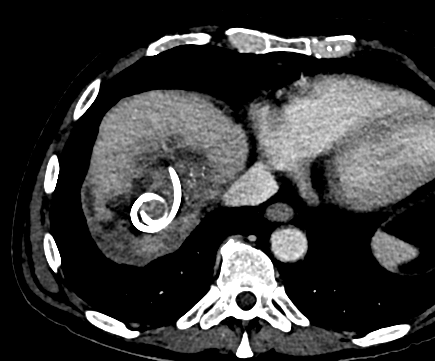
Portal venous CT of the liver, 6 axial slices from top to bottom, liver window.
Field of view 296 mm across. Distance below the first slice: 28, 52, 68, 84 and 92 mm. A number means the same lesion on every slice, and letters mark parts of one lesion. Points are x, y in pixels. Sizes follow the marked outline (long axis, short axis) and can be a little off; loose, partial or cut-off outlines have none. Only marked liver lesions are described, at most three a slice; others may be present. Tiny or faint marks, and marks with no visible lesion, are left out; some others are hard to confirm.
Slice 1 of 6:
(1) Large heterogeneous lesion mainly in the right lobe. It may consist of adjoining lesions. A markedly hyperattenuating focus of over 1000 HU lies within it. Position: (161, 171).
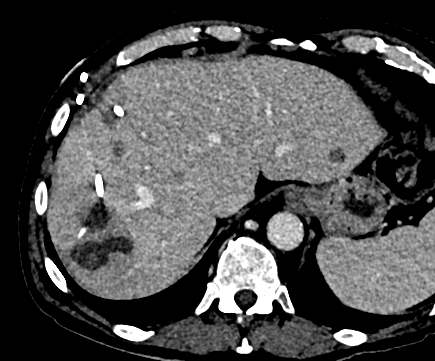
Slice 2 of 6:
There are at least five marked areas on this slice; they are parts of at least four liver lesions. (1a) Hypoattenuating part, 46 x 38 mm overall, in the right liver lobe, posteriorly, at (104, 241). (2) 12 x 10 mm round hypoattenuating lesion in the left liver lobe, at (337, 155). (3) Hypoattenuating lesion in the right liver lobe, anteriorly, at (110, 118). This slice passes near its upper end. Part 1a's attenuation is about 35 HU; the adjacent liver is about 105 HU. It enhances only in part, measuring from about 15 to 90 HU.
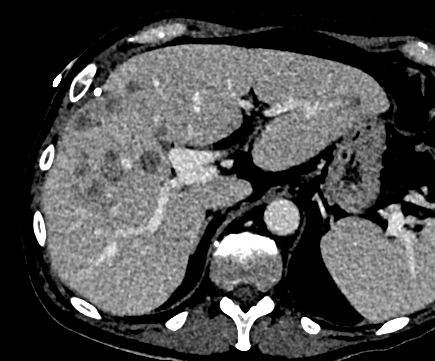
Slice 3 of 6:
This slice shows seven marked areas, which belong to four liver lesions. (4a) Lobulated hypoattenuating part in the right lobe, at (91, 184). This slice passes near its upper end. (4b) Rounded hypoattenuating part, in the right lobe, at (149, 161). This slice passes near its upper end. (3a) Hypoattenuating part, 14 x 11 mm, in the right lobe, toward the front, at (83, 122). Part 4a is hypoattenuating to the liver parenchyma by about 20 HU (90 versus 110 HU). It could be a cluster of lesions or two adjacent lesions that have merged.
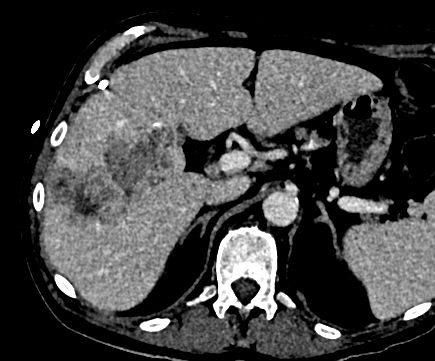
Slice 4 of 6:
(4) There is a lobulated hypoattenuating mass mainly in the right lobe, measuring about 96 x 47 mm overall. It measures about 80 HU against about 115 HU in the liver around it. It enhances unevenly, from about 40 to 110 HU.
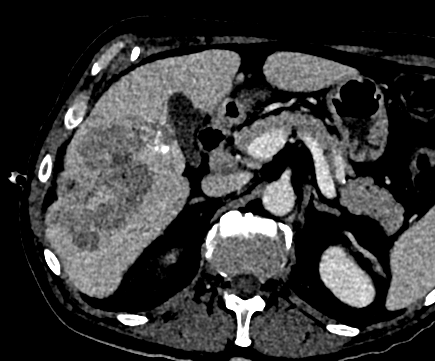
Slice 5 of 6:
(4) There is a hypoattenuating mass in the right lobe, measuring about 103 x 61 mm. It measures about 85 HU against about 115 HU in the liver around it. It shows heterogeneous contrast enhancement, from about 60 to 115 HU.
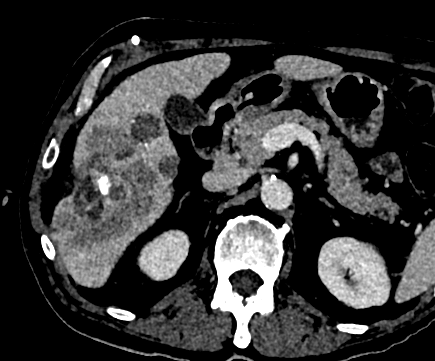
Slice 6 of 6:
(4) A large lobulated hypoattenuating lesion is seen mainly in the right lobe. Its attenuation is about 75 HU; the adjacent liver is about 110 HU. It is heterogeneous, ranging from about 40 to 115 HU. Location on the image: (113, 187).
Conclusion: Marked liver lesions in both lobes; areas that are separate on one slice join above or below it.